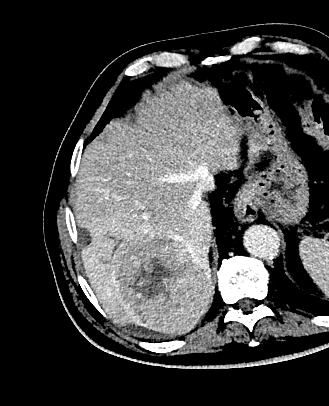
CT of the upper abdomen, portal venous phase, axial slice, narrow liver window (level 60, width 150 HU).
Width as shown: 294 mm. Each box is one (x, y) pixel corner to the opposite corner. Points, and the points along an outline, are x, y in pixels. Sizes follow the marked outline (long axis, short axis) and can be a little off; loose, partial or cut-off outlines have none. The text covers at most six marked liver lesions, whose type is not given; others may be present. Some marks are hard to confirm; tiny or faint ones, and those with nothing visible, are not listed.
Findings: This slice shows two marked liver lesions. (1) 96 by 71 mm oval mildly hypoattenuating lesion in the right liver lobe, within (116, 236) to (212, 331). (2) Poorly enhancing, hypoattenuating focal lesion, 16 by 14 mm, in the right hepatic lobe, within (76, 228) to (91, 245). Lesion 1 measures about 80 HU against about 90 HU in the liver around it.
Impression: Multiple liver lesions in the right lobe, up to 9.6 cm here.